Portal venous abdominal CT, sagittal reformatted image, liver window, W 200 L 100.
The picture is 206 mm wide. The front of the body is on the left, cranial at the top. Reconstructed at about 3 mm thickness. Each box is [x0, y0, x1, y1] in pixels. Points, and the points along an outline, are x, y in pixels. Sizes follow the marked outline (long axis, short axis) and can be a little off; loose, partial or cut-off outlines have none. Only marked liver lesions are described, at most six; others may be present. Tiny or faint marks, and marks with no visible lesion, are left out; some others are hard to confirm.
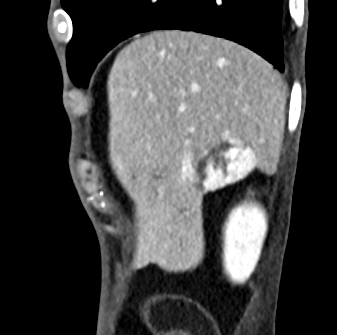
A heterogeneously enhancing mass lesion is seen in the right liver lobe, posteriorly. Its values run from about 75 to 200 HU. Position: (229, 163).